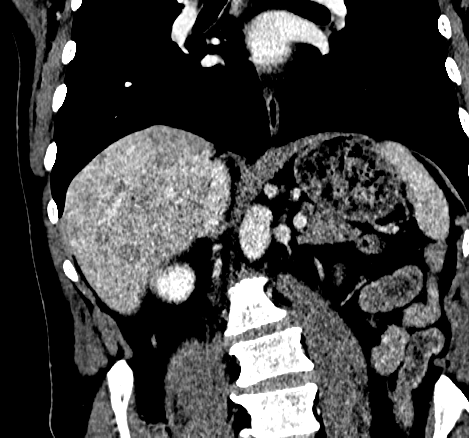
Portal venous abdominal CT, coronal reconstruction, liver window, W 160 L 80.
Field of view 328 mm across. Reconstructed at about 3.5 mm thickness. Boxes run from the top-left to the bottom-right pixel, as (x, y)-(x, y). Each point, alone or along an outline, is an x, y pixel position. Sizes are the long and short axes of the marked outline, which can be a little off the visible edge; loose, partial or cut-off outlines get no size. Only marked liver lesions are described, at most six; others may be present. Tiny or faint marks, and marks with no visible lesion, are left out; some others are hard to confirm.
On this image: This plane shows at least three marked areas, which belong to at least two liver lesions. (1a) Mildly hypoattenuating part in the right liver lobe, at (138, 205). (1b) Faintly hypoattenuating part in the right lobe, at (107, 234). (2) Slightly hypoattenuating lesion in the right hepatic lobe, at (164, 156). Part 1a is hypoattenuating to the liver parenchyma by about 15 HU (85 versus 100 HU).
IMPRESSION: Multiple liver lesions in the right lobe. All are hypoattenuating to the liver.